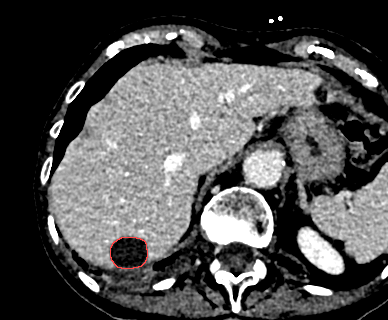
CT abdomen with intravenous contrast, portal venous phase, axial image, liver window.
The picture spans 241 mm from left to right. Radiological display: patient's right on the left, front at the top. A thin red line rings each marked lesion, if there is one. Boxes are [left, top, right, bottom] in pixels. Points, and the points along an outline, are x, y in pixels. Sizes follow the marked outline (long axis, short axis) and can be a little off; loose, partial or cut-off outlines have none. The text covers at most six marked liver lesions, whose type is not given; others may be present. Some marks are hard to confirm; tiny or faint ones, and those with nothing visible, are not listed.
Round hypoattenuating lesion in the right liver lobe, posteriorly, about 2.3 x 2.0 cm. It is hypoattenuating to the liver parenchyma by about 95 HU (10 versus 105 HU). Its margin is well defined.